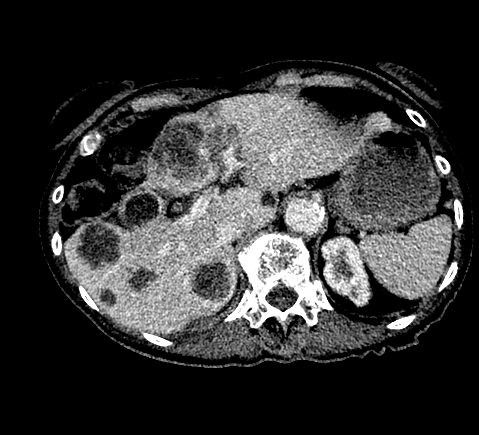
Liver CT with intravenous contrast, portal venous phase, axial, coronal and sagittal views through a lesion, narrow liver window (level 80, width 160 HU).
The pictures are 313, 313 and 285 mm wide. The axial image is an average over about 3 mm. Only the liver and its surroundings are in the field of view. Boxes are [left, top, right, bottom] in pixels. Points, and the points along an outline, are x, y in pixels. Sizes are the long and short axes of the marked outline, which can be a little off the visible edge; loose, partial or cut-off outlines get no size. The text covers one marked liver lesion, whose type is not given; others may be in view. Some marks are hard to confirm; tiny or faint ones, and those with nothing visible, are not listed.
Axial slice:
This slice shows a hypoattenuating mass in the right liver lobe, about 30 by 27 mm. Its attenuation is about 30 HU; the adjacent liver is about 105 HU. Outline: 93,224 103,225 113,231 118,237 119,256 114,262 106,263 98,267 92,267 79,255 77,249 79,245 79,236 86,227.
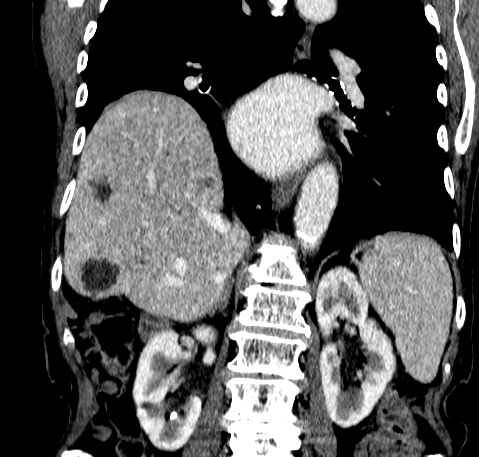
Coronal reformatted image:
27 by 24 mm. Its outline runs through 89,258 105,258 111,263 116,264 118,267 119,274 116,282 106,291 94,294 93,292 86,291 83,288 79,272 82,264.
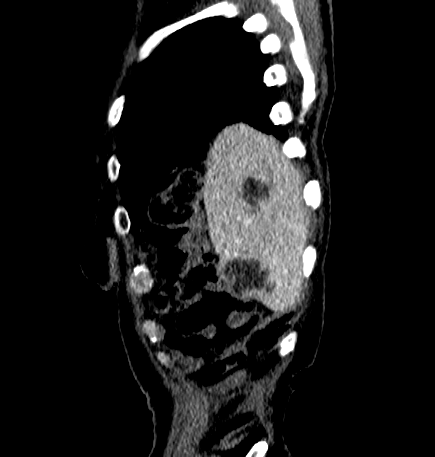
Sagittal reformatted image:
35 by 26 mm. Outline: 234,258 254,258 259,261 267,271 268,282 273,286 271,291 253,289 252,291 244,292 243,294 237,294 234,292 224,274 225,264 227,261 233,260.
Summary: The lesion is 2.8 x 3.3 x 2.4 cm in extent (transverse x anteroposterior x craniocaudal), about 9.9 mL.